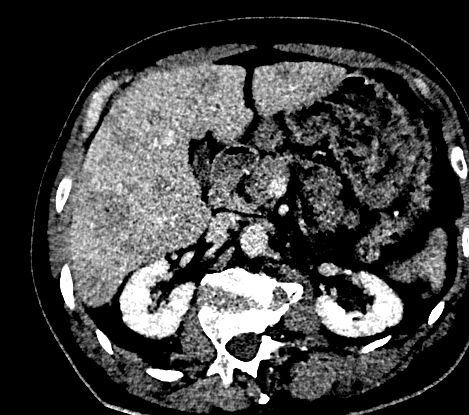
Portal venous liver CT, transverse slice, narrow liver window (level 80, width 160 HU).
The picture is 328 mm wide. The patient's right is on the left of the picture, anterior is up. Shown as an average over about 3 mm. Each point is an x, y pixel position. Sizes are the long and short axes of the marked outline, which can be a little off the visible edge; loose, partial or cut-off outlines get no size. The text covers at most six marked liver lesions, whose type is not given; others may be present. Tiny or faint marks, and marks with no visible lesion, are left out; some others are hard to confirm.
Findings: At least seven marked liver lesions are seen on this slice. (1) Mildly hypoattenuating mass lesion, 5.0 x 3.0 cm, in the right liver lobe, at (111, 213). (2) Slightly hypoattenuating lesion in the right lobe, at (97, 281). (3) Round slightly hypoattenuating lesion, 2.2 x 1.8 cm, in the left liver lobe, at (205, 83). (4) Hypoattenuating lesion, mainly in the right lobe, at (123, 138). (5) Round hypoattenuating focal lesion in the liver, at (161, 183). It is larger on the slices below. (6) 1.0 x 0.9 cm hypoattenuating lesion in the liver, at (154, 117). Lesion 1's attenuation is about 85 HU; the adjacent liver is about 100 HU.
Summary: Multiple liver lesions in both lobes. All are hypoattenuating to the liver.